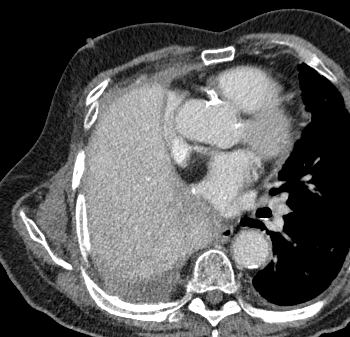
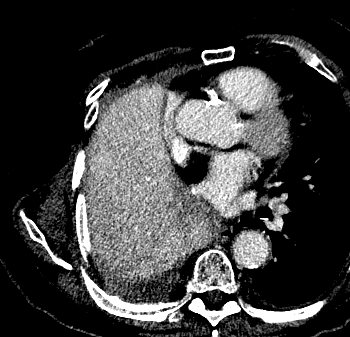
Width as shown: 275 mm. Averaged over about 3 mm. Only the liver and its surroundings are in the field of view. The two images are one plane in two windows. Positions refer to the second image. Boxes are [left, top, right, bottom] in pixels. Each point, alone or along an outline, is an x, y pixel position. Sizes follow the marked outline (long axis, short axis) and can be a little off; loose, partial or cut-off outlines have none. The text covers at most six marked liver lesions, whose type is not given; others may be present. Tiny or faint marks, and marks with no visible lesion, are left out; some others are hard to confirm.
Portal venous abdominal CT, transverse slice, soft-tissue window, then liver window.
{"findings": "This slice shows a hypoattenuating lesion in the liver.", "appearance": "It measures about 80 HU against about 110 HU in the liver around it. It could be a cluster of lesions or two adjacent lesions that have merged.", "position": "(190, 203).", "impression": "Hypoattenuating lesion in the liver."}